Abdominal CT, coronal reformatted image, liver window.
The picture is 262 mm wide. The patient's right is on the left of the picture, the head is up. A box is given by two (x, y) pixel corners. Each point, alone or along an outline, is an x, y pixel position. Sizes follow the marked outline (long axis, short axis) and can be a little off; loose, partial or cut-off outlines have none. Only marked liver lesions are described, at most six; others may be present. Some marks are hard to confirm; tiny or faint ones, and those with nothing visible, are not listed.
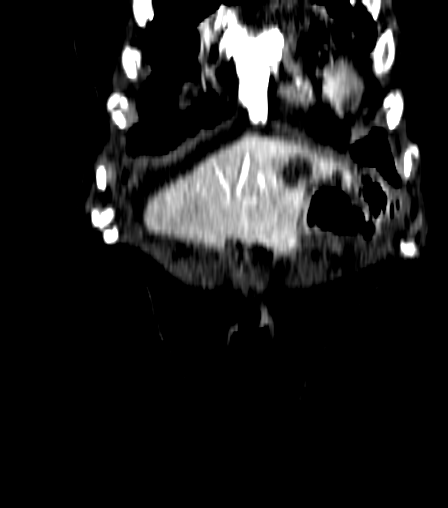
A hypoattenuating focal lesion is seen in the left lobe; it measures about 2.1 x 2.0 cm on this plane. Its attenuation is about 55 HU; the adjacent liver is about 145 HU. Its edge follows (296, 154) (298, 158) (304, 158) (305, 162) (309, 162) (311, 171) (310, 178) (308, 182) (304, 183) (304, 187) (284, 187) (282, 179) (279, 178) (277, 162) (286, 162) (287, 158) (295, 158).